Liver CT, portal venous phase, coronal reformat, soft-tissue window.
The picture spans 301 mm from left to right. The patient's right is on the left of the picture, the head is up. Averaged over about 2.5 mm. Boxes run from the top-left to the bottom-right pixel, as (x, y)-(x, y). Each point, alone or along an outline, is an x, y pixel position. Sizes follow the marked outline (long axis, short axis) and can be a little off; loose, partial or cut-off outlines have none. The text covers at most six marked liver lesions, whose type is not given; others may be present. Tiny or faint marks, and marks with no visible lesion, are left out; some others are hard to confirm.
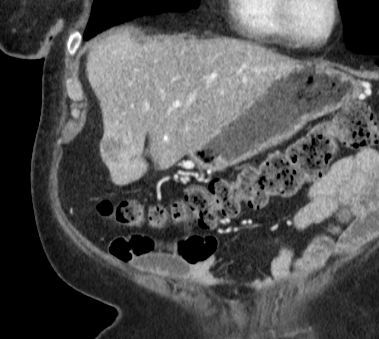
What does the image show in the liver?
Hypoattenuating lesion in the right hepatic lobe, abutting the liver capsule, about 1.9 x 1.5 cm.
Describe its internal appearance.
Its attenuation is about 70 HU; the adjacent liver is about 115 HU.
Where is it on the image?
Position: (102, 137)-(122, 160).